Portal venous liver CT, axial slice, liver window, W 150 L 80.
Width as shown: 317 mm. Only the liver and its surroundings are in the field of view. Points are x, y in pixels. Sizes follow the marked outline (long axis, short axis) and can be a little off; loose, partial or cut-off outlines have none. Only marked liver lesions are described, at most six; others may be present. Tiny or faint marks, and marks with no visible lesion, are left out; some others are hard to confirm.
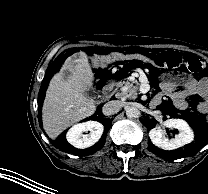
On this image: Two marked liver lesions are seen on this slice. (1) Faintly hypoattenuating lesion in the liver, at (75, 59). (2) Hypoattenuating lesion, 17 x 14 mm, in the right hepatic lobe, at (66, 75). Lesion 1 is hypoattenuating to the liver parenchyma by about 15 HU (80 versus 95 HU).
Conclusion: Two liver lesions on this slice.